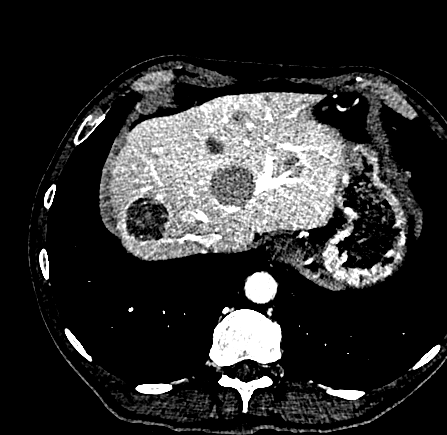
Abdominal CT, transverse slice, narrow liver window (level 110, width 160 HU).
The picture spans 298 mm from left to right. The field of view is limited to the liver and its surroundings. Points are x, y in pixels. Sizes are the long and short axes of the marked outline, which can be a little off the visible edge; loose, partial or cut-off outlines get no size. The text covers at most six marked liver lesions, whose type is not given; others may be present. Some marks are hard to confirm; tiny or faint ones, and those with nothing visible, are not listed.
Findings: Five focal liver lesions are marked on this slice. (1) Rounded hypoattenuating lesion, 30 by 27 mm, in the left lobe, at (233, 185). (2) 30 by 29 mm round hypoattenuating mass mainly in the right lobe, at (146, 218). (3) Hypoattenuating lesion, 14 by 11 mm, in the left liver lobe, at (292, 164). (4) Ovoid hypoattenuating lesion, 12 by 9 mm, in the left liver lobe, at (214, 146). (5) Round hypoattenuating lesion in the left liver lobe, at (238, 116). It is larger on the slices below. Lesion 1's attenuation is about 100 HU; the adjacent liver is about 155 HU. Its margin is well defined.
Impression: Five liver lesions in both lobes, the largest 3.0 cm on this slice. All are hypoattenuating to the liver.